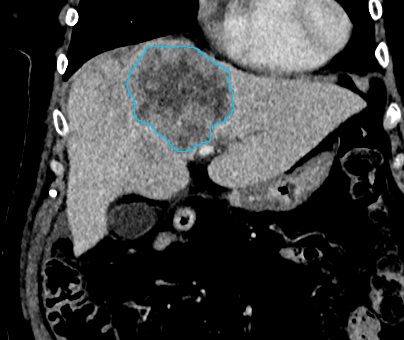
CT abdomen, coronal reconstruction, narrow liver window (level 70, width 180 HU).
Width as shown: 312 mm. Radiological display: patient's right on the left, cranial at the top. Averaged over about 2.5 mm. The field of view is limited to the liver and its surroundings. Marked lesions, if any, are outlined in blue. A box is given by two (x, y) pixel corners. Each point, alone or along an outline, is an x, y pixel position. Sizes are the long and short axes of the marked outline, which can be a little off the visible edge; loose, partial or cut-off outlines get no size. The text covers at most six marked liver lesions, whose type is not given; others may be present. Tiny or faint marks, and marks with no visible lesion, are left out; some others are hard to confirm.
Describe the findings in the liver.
There is a round hypoattenuating mass lesion mainly in the left lobe, measuring about 8.5 x 7.5 cm.
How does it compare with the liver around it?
It is hypoattenuating to the liver parenchyma by about 35 HU (50 versus 85 HU).